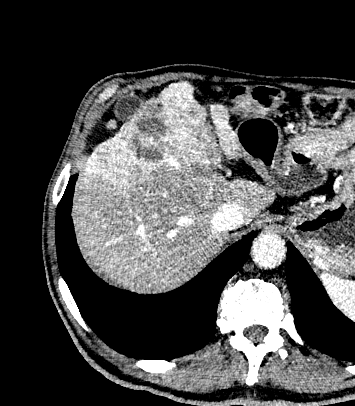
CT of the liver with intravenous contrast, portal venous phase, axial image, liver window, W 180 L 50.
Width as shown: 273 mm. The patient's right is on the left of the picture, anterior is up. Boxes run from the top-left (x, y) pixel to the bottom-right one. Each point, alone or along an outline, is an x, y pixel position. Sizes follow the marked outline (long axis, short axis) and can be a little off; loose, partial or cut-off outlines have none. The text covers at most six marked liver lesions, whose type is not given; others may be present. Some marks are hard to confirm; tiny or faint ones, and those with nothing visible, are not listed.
Findings: This slice shows at least two marked liver lesions. (1) 47 x 26 mm hypoattenuating lesion in the liver, outline 151,101 158,101 162,104 161,114 166,126 165,133 161,138 163,145 162,157 157,161 149,160 138,156 131,146 131,138 135,130 136,119 144,107. (2) Hypoattenuating lesion, in the left hepatic lobe, at (193, 113). It is larger on the slices below. Lesion 1 measures about 55 HU against about 95 HU in the liver around it. It is partially enhancing, ranging from about 30 to 100 HU.
IMPRESSION: Multiple liver lesions, up to 4.7 cm here.